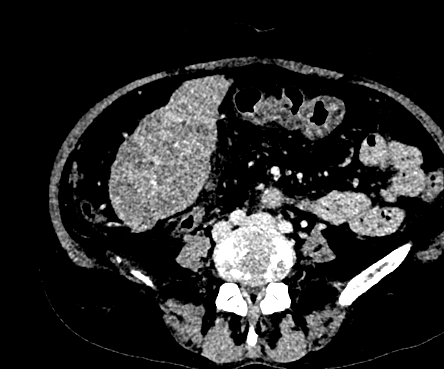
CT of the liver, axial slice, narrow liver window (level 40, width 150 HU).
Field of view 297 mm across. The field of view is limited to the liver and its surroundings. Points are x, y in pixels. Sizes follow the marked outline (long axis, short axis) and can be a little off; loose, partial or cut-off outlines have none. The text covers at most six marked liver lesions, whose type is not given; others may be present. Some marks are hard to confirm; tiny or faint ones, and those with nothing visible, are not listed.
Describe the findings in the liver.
A hypoattenuating lesion is seen in the liver.
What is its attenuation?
Its attenuation is about 35 HU; the adjacent liver is about 55 HU.
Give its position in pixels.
It lies at (200, 130).